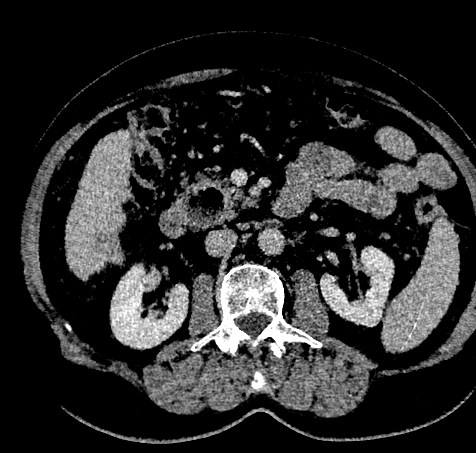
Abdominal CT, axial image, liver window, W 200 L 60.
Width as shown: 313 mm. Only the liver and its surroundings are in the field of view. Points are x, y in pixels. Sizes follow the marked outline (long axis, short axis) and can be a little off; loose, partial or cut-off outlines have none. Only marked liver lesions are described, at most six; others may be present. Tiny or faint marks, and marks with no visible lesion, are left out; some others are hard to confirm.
{"findings": "Rounded slightly hypoattenuating focal lesion in the right lobe, about 17 by 15 mm.", "appearance": "It measures about 65 HU against about 80 HU in the liver around it.", "position": "It lies at (102, 243).", "impression": "Rounded slightly hypoattenuating focal lesion, 1.7 cm, in the right lobe."}